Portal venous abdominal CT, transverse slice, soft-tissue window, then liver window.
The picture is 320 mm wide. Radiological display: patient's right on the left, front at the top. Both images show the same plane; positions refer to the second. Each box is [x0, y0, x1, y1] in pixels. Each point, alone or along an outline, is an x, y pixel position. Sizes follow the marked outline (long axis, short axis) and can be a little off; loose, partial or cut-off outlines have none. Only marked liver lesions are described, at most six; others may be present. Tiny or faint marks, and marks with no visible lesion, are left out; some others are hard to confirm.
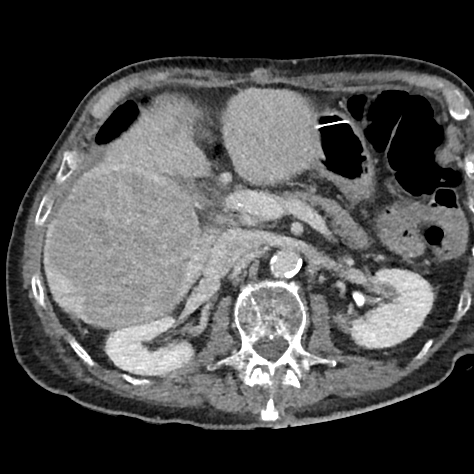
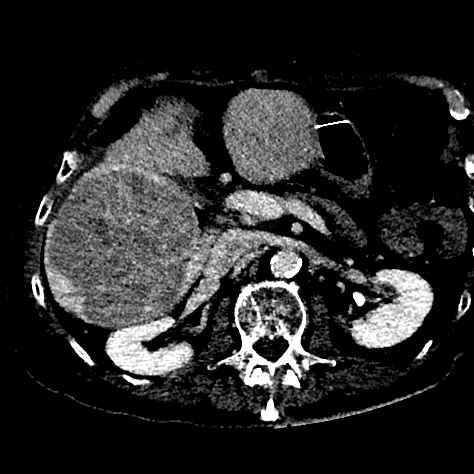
- Findings: Two marked liver lesions are seen on this slice. (1) 10.7 x 9.8 cm round hypoattenuating mass lesion mainly in the right lobe, within [48, 172, 193, 328]. (2) Hypoattenuating focal lesion, in the liver, at (184, 120).
- Appearance: Lesion 1's attenuation is about 95 HU; the adjacent liver is about 120 HU.
- Impression: Two liver lesions, the largest 10.7 cm on this slice.